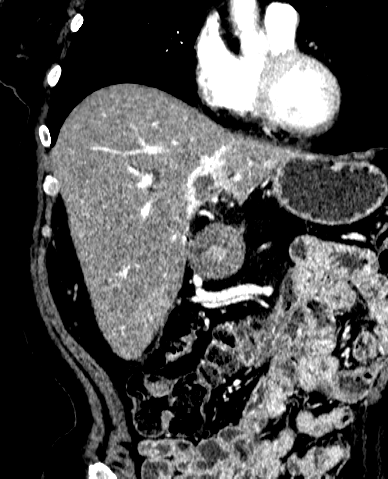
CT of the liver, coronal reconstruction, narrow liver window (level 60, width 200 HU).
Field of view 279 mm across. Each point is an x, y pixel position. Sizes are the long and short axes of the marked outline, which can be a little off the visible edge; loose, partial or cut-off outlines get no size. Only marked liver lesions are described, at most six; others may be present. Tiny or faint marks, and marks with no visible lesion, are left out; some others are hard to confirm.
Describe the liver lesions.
A hypoattenuating lesion is seen in the liver; it measures about 14 x 12 mm on this plane.
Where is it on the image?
Location on the image: (203, 184).